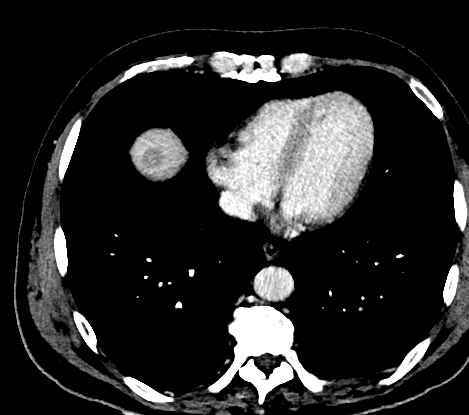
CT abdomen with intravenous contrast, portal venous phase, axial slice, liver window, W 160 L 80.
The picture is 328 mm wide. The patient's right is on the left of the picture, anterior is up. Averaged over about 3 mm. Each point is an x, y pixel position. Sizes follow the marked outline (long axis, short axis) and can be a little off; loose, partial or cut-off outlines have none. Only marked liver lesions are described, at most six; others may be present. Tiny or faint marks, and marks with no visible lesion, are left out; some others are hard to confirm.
FINDINGS: This slice shows a round hypoattenuating lesion in the liver, about 1.3 x 1.2 cm. Its attenuation is about 90 HU; the adjacent liver is about 110 HU. Location on the image: (154, 157).
Conclusion: Round hypoattenuating lesion in the liver, 1.3 cm on this slice.